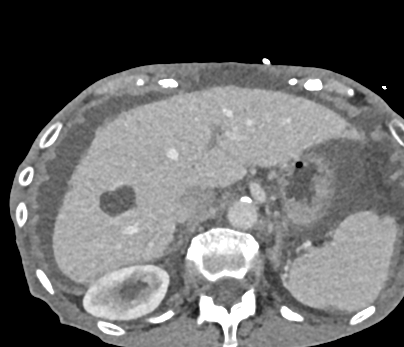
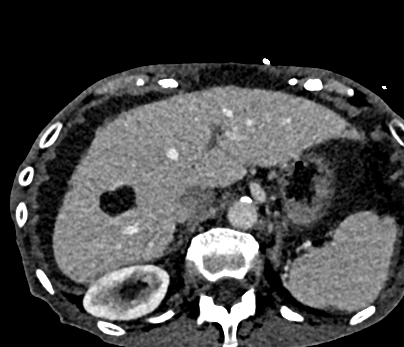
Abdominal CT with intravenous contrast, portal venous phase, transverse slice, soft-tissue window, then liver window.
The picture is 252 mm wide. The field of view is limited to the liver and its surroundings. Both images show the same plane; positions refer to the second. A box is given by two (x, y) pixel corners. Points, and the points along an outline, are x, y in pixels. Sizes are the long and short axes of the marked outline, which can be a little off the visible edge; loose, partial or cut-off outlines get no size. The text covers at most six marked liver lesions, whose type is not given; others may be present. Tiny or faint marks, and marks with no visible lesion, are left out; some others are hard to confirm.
On this image: There is a hypoattenuating focal lesion in the right liver lobe, measuring about 21 by 15 mm. It measures about 10 HU against about 110 HU in the liver around it. Its margin is well defined. Its bounding box is (102, 187)-(133, 214).
Impression: Hypoattenuating focal lesion in the right liver lobe, 2.1 cm on this slice.